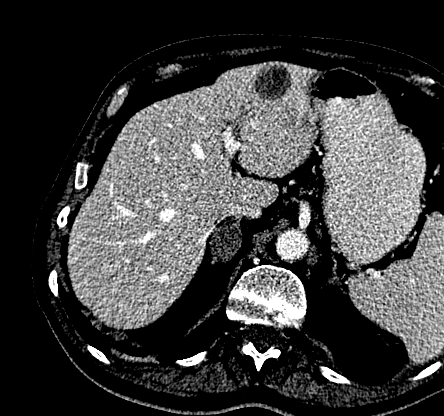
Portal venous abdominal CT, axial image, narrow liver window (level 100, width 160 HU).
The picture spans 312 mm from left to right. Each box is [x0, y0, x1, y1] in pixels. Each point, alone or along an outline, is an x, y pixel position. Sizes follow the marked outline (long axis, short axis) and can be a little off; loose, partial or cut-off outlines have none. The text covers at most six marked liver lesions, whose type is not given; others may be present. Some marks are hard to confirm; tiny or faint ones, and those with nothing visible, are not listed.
This slice shows two marked areas that join into one lesion outside it. (1a) 26 x 24 mm round hypoattenuating, poorly enhancing part in the left liver lobe, outline 274,65 285,68 289,75 290,84 281,97 269,99 261,96 258,93 255,88 255,81 257,75 262,69. (1b) Hypoattenuating part in the left liver lobe, at (304, 122). Part 1a measures about 50 HU against about 115 HU in the liver around it.